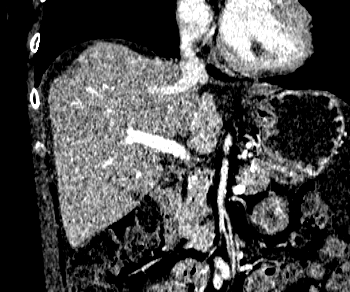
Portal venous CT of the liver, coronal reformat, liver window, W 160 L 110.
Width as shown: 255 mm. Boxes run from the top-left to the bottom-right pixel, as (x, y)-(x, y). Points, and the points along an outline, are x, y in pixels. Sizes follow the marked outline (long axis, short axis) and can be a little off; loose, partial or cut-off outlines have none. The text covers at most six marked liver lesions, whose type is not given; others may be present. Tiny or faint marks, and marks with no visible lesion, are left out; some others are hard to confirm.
This plane shows a hypoattenuating lesion in the right lobe, about 9 by 6 mm. Position: (129, 191)-(140, 199).